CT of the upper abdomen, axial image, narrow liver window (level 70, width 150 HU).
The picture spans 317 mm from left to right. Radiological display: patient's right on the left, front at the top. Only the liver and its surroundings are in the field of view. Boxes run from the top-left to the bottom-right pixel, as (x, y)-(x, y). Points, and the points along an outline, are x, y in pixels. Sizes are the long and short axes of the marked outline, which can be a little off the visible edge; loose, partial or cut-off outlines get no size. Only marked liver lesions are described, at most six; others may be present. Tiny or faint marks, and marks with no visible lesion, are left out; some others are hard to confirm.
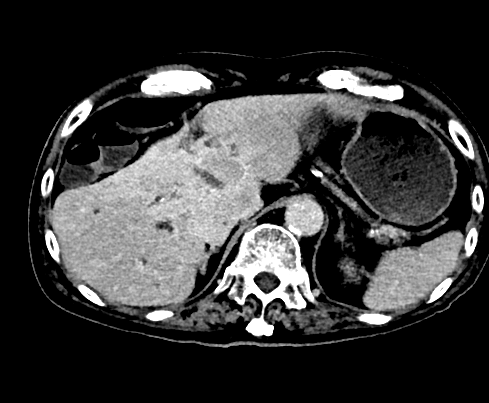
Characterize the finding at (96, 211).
Hypoattenuating lesion in the right lobe, about 4 mm. It is too small to characterize.
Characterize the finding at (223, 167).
Lobulated slightly hypoattenuating lesion in the liver. This slice passes near its lower end. It measures about 95 HU against about 105 HU in the liver around it. Its outline is notched, as when neighboring lesions touch.